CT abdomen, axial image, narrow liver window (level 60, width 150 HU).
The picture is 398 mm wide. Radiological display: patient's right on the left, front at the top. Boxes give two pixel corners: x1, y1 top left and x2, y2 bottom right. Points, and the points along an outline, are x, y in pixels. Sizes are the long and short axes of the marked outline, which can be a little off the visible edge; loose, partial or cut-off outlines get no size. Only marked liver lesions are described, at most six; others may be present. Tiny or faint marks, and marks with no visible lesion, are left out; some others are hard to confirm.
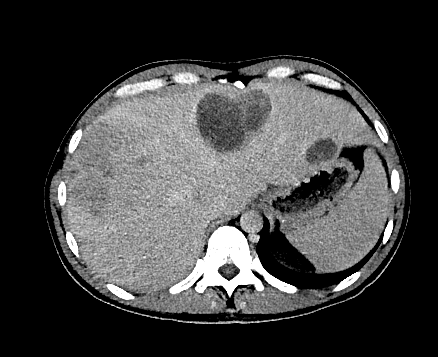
{"findings": "This slice shows at least three marked liver lesions. (1) Hypoattenuating mass, 70 x 58 mm, in the left liver lobe, within x1=197 y1=90 x2=270 y2=152. (2) Oval hypoattenuating mass lesion, 30 x 20 mm, in the left hepatic lobe, within x1=306 y1=138 x2=336 y2=164. (3) Faintly hypoattenuating lesion in the liver, at (197, 195).", "appearance": "Lesion 1's attenuation is about 35 HU; the adjacent liver is about 80 HU.", "impression": "Multiple liver lesions, up to 7.0 cm here. All are hypoattenuating to the liver."}